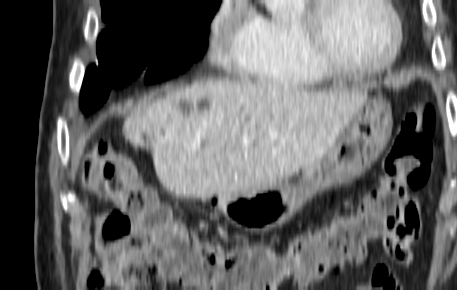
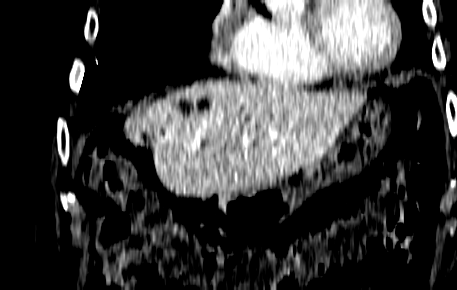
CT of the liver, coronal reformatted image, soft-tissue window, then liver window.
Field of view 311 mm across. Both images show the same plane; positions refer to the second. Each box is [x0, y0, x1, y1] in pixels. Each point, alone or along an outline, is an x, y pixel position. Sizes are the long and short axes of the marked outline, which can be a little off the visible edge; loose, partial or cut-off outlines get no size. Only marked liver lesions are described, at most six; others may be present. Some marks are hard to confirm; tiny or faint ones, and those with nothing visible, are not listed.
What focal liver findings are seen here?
This plane shows at least three marked liver lesions. (1) 1.3 x 0.9 cm ovoid hypoattenuating focal lesion in the liver, outline 181,99 187,99 187,102 191,103 191,109 188,116 182,116 180,113 179,103 181,102. (2) Round hypoattenuating lesion, 1.0 x 0.9 cm, in the left hepatic lobe, outline 199,99 208,99 208,109 198,109 197,103 199,102. (3) 0.9 x 0.6 cm hypoattenuating lesion in the liver, outline 142,132 147,132 150,142 143,142 143,139 141,138. At this size, lesion 3 is too small to characterize.
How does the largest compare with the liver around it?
Lesion 1 measures about 35 HU against about 125 HU in the liver around it.